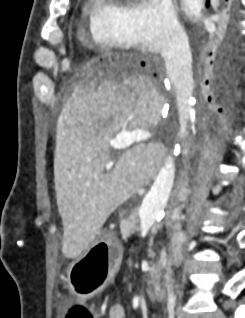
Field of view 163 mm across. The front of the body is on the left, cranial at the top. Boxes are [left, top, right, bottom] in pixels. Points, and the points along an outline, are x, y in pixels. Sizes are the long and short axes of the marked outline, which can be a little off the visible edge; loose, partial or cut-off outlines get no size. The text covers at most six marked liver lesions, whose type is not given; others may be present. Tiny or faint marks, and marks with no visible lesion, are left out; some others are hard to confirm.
Portal venous CT of the liver, sagittal reconstruction, soft-tissue window.
There is a hypoattenuating focal lesion in the liver. Its attenuation is about 80 HU; the adjacent liver is about 100 HU. Location on the image: (101, 121).